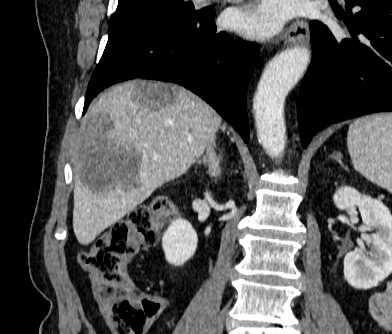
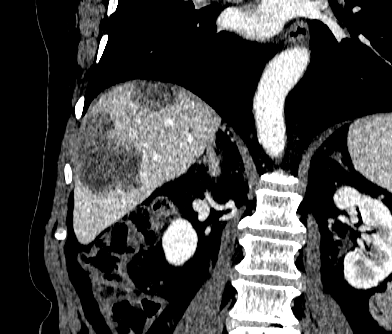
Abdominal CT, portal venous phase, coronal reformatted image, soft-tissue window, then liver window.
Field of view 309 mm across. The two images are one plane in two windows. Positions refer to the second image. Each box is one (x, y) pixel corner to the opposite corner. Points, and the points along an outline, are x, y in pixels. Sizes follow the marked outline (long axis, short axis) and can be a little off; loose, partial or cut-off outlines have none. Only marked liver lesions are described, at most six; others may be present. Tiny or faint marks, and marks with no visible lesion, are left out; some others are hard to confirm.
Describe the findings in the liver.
Two marked liver lesions are seen on this plane. (1) 70 by 53 mm hypoattenuating, poorly enhancing lesion in the right liver lobe, within (76, 111) to (142, 193). (2) 40 by 26 mm ovoid poorly enhancing, hypoattenuating lesion in the right lobe, within (130, 79) to (179, 110).
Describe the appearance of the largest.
Lesion 1 measures about 50 HU against about 115 HU in the liver around it.